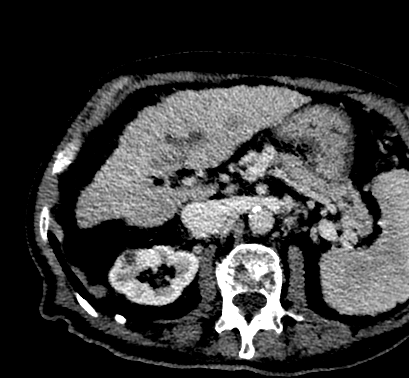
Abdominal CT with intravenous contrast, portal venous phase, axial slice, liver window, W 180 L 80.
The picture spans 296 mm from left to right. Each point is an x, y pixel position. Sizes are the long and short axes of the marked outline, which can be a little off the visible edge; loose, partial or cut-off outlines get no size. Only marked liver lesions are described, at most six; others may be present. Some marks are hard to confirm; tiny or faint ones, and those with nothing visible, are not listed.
A poorly enhancing, hypoattenuating lesion is seen in the liver. It measures about 55 HU against about 95 HU in the liver around it. Position: (186, 144).